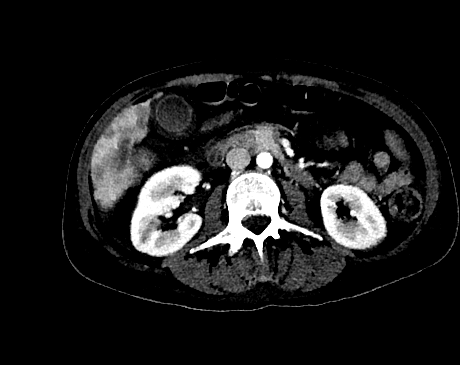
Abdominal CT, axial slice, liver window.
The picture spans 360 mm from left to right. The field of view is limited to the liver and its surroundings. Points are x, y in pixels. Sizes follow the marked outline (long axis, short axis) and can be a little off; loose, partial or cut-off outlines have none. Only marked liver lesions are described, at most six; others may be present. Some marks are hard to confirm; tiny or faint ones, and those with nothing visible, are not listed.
{"findings": "One marked liver lesion appears as two separate parts on this slice. (1a) Hypoattenuating part in the right lobe, at (115, 168). This slice passes near its lower end. (1b) Hypoattenuating part in the right hepatic lobe, anteriorly, at (141, 122). This slice passes near its lower end.", "appearance": "Part 1a's attenuation is about 70 HU; the adjacent liver is about 95 HU. It is heterogeneous, ranging from about 40 to 100 HU."}